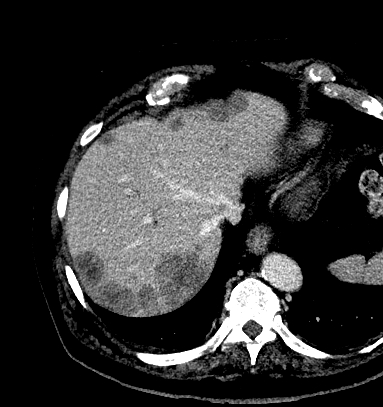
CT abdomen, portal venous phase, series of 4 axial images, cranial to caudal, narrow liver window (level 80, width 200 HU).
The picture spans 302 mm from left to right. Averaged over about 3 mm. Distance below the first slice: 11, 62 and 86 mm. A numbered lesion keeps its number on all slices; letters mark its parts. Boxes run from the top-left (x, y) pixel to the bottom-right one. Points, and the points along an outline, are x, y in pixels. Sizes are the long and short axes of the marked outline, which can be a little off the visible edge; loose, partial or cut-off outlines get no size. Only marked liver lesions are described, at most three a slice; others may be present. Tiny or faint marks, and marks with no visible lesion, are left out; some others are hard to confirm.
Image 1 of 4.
Four focal liver lesions are marked on this slice. (1) Poorly enhancing, hypoattenuating mass lesion in the right liver lobe, subcapsular, 10.8 x 4.2 cm overall, outline 195,249 210,265 201,286 174,306 158,302 151,309 134,313 97,301 74,265 78,254 93,251 103,261 107,281 128,285 135,277 139,283 151,285 163,255. (2) 3.2 x 2.0 cm ovoid hypoattenuating, poorly enhancing lesion in the left liver lobe, subcapsular, within (209, 92) to (247, 121). (3) Rounded hypoattenuating, poorly enhancing focal lesion in the right liver lobe, toward the front, at (107, 139). It is larger on the slices below. Lesion 1 measures about 60 HU against about 100 HU in the liver around it. Its outline is notched, as when neighboring lesions touch.
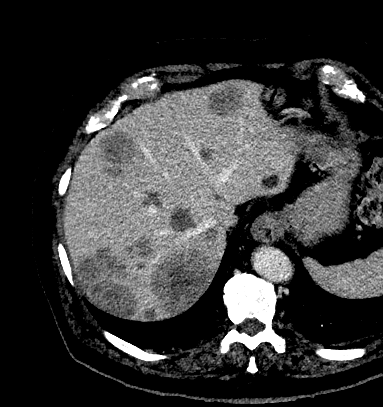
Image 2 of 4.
This slice shows ten marked areas, which belong to seven liver lesions. (1a) 5.9 x 4.2 cm ovoid poorly enhancing, hypoattenuating part mostly in the right hepatic lobe, abutting the liver capsule, within (150, 248) to (215, 313). (1b) 6.0 x 4.0 cm poorly enhancing, hypoattenuating part in the right lobe, toward the back, abutting the liver capsule, within (77, 247) to (139, 317). (3) Hypoattenuating lesion, 3.8 x 3.1 cm, in the right lobe, anteriorly, within (98, 130) to (137, 177). Part 1a is hypoattenuating to the liver parenchyma by about 40 HU (55 versus 95 HU).
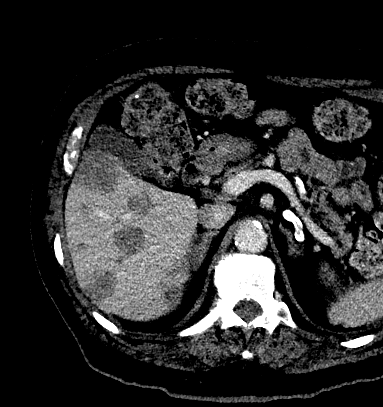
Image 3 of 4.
There are at least seven marked areas on this slice; they are parts of at least four liver lesions. (4) 3.8 x 3.5 cm rounded hypoattenuating, poorly enhancing mass in the right lobe, within (74, 149) to (120, 193). (5) Round hypoattenuating focal lesion, 2.8 x 2.4 cm, in the right liver lobe, toward the back, within (82, 270) to (115, 301). (1a) Poorly enhancing, hypoattenuating part, in the right hepatic lobe, at (129, 240). It is larger on the slices above. Lesion 4 is hypoattenuating to the liver parenchyma by about 40 HU (55 versus 95 HU).
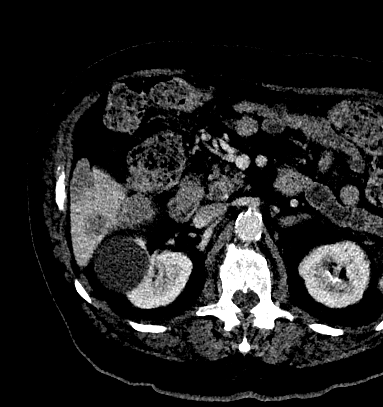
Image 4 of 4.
This slice shows three marked liver lesions. (1) Round lesion, in the right liver lobe, at (139, 208). This slice passes near its lower end. (4) Hypoattenuating, poorly enhancing lesion, in the right lobe, at (84, 180). (6) 2.0 x 1.8 cm poorly enhancing, hypoattenuating lesion in the right lobe, within (84, 213) to (107, 235).
Summary: The scan holds more than 15 marked liver lesions in both lobes. The largest spans 118 mm transverse, 108 mm anteroposterior and 117 mm craniocaudal, volume about 260 mL.